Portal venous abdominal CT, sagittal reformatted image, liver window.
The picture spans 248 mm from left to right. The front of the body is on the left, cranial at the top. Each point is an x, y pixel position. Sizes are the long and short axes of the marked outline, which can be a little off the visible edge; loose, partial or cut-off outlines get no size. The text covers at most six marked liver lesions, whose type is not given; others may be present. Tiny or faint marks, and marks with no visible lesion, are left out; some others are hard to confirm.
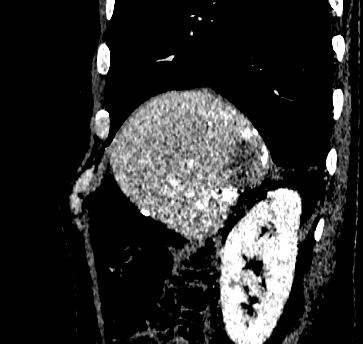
Findings: Hypoattenuating mass in the right liver lobe, toward the back. It measures about 70 HU against about 110 HU in the liver around it. It lies at (246, 154).
IMPRESSION: Hypoattenuating mass in the right liver lobe on this plane.